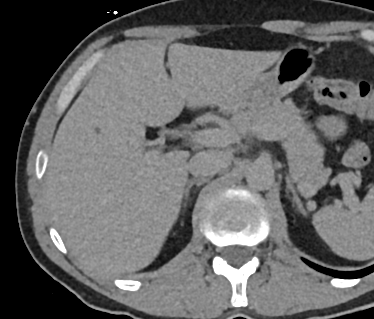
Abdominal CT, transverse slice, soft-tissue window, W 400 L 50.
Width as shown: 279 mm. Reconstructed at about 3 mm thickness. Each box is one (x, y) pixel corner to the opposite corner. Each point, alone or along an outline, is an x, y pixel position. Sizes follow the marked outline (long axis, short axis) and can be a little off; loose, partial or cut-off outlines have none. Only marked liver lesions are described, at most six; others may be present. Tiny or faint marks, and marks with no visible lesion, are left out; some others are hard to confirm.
Findings: There is a hypoattenuating lesion in the right lobe, measuring about 0.6 cm. It is too small to characterize. Location on the image: (94, 127) to (100, 133).
Conclusion: Hypoattenuating lesion, 6 mm, in the right lobe.